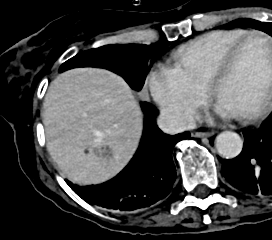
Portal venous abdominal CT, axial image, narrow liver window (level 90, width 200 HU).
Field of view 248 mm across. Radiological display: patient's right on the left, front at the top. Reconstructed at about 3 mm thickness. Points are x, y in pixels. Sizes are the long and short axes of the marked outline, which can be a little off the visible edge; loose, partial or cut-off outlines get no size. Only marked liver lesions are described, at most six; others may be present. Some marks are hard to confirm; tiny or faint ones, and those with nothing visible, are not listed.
Description: Two focal liver lesions are marked on this slice. (1) Hypoattenuating lesion in the right liver lobe, at (106, 152). (2) Hypoattenuating lesion, 0.6 cm, in the right lobe, at (86, 151). At this size, lesion 2 is too small to characterize. Lesion 1 measures about 80 HU against about 110 HU in the liver around it.
Summary: Two liver lesions in the right lobe on this slice.